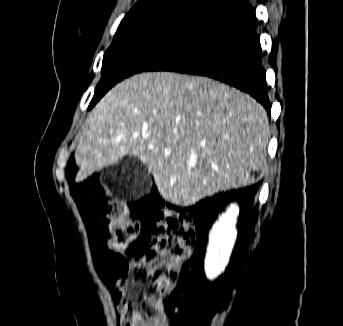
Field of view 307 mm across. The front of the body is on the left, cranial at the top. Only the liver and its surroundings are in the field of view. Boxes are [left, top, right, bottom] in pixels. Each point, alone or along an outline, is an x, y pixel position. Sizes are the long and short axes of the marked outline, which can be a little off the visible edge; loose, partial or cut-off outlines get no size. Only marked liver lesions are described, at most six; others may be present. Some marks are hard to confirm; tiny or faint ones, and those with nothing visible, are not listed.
CT of the liver, portal venous phase, sagittal reformat, liver window, W 160 L 60.
{"findings": "This plane shows a round hypoattenuating lesion in the right liver lobe, about 10 x 8 mm.", "appearance": "It measures about 20 HU against about 70 HU in the liver around it.", "position": "Its edge follows 251,170 257,170 259,172 258,178 252,178 250,176.", "impression": "Round hypoattenuating lesion in the right liver lobe, 1.0 cm on this plane."}